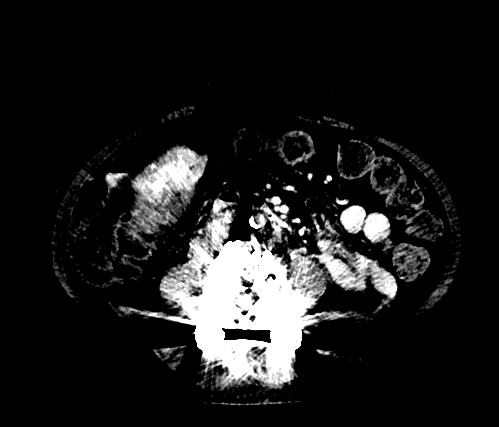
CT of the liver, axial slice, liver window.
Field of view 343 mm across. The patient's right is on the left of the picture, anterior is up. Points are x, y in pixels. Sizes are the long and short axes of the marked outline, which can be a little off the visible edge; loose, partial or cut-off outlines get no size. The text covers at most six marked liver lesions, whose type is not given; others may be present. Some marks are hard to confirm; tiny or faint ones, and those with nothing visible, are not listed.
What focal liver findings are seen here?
There is a large mass lesion in the liver. It is larger on the slices above.
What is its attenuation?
Its attenuation is heterogeneous.
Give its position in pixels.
It lies at (179, 170).